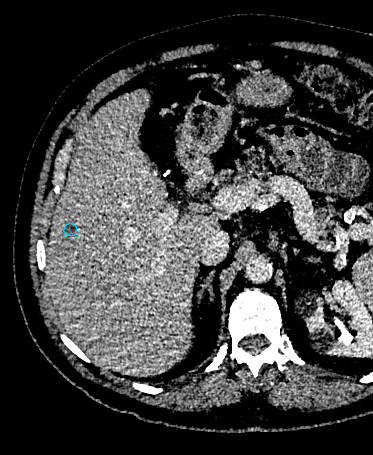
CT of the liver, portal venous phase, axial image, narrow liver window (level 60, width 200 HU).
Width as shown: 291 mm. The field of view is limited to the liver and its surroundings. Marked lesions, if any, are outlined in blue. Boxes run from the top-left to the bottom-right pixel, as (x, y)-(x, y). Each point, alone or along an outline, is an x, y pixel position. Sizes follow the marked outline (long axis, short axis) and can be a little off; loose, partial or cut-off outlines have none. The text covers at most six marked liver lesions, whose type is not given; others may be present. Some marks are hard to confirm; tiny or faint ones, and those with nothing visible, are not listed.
{"findings": "Hypoattenuating focal lesion in the right hepatic lobe, about 9 mm. It is too small to characterize.", "impression": "Hypoattenuating focal lesion, 9 mm, in the right hepatic lobe."}